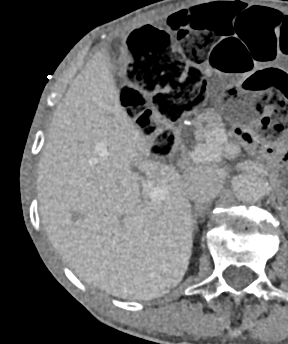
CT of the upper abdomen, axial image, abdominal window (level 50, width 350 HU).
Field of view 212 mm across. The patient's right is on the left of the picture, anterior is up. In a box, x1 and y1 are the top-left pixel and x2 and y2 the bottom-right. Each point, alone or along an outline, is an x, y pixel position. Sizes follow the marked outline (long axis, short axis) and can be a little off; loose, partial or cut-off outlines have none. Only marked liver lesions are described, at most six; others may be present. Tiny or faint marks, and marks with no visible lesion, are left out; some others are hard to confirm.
FINDINGS: This slice shows an oval hypoattenuating lesion in the right lobe, about 10 by 7 mm. It measures about 55 HU against about 105 HU in the liver around it. Position: x1=72 y1=212 x2=84 y2=221.
Impression: Oval hypoattenuating lesion, 1.0 cm, in the right lobe.